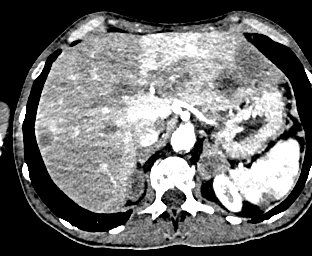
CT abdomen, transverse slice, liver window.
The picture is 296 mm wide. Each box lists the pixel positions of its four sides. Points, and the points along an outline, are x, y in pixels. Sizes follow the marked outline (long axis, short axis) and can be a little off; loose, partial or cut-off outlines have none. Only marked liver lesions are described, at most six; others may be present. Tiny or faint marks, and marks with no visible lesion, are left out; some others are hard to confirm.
There are five marked areas on this slice; they are parts of three liver lesions. (1a) Large lobulated hypoattenuating part, in the left hepatic lobe, subcapsular, at (248, 68). (1b) Hypoattenuating part, 47 by 32 mm, in the left lobe, within left=149, top=58, right=197, bottom=96. (2) Hypoattenuating focal lesion, in the right lobe, subcapsular, at (45, 137). (3) 13 by 12 mm lesion in the liver, within left=154, top=118, right=166, bottom=131. (1c) Hypoattenuating part in the left liver lobe, at (143, 88). Part 1a measures about 60 HU against about 100 HU in the liver around it. It is heterogeneous, ranging from about 30 to 100 HU. Its outline is notched, as when neighboring lesions touch.